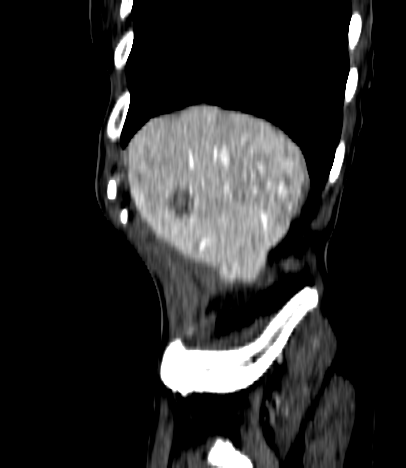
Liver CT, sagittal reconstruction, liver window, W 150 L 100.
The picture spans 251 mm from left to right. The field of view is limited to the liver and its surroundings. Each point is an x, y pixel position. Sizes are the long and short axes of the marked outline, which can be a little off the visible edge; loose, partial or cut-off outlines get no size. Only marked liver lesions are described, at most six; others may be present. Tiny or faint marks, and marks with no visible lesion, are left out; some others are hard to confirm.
This plane shows a hypoattenuating lesion in the liver, about 18 x 15 mm. It measures about 80 HU against about 125 HU in the liver around it.